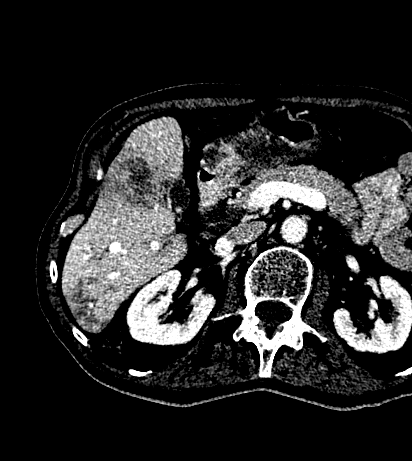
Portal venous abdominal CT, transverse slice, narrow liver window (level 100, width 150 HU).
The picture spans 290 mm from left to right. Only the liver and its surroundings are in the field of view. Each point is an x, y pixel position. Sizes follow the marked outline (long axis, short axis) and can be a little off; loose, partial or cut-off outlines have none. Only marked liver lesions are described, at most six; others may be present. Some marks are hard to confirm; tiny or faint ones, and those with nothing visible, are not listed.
Findings: Two marked liver lesions are seen on this slice. (1) Hypoattenuating mass, 4.4 x 3.4 cm, in the right lobe, at (132, 177). (2) Hypoattenuating lesion in the right liver lobe, posteriorly, subcapsular, at (83, 300). Lesion 1's attenuation is about 80 HU; the adjacent liver is about 115 HU. It shows heterogeneous contrast enhancement, from about 45 to 110 HU.
Summary: Multiple liver lesions in the right lobe.